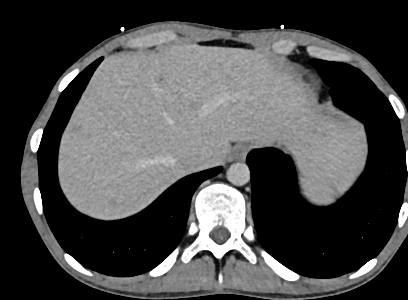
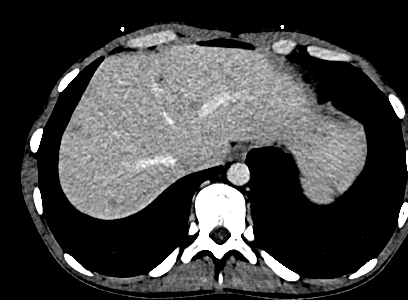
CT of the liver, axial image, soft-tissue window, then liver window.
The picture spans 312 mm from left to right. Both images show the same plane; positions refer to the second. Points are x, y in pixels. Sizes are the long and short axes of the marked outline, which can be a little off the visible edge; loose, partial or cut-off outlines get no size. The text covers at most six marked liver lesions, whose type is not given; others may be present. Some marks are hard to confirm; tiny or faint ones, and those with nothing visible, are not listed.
Findings: Two marked liver lesions are seen on this slice. (1) 0.7 cm hypoattenuating lesion in the right liver lobe, at (76, 128). (2) Hypoattenuating focal lesion, 0.6 cm, in the liver, at (160, 78). Both are too small to characterize.
Impression: Two liver lesions, the largest 7 mm on this slice.